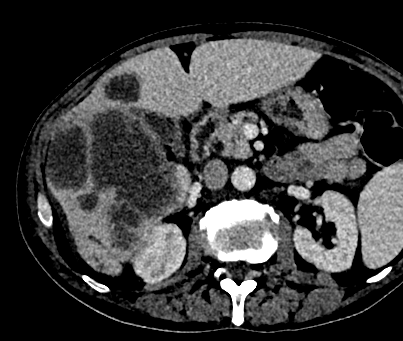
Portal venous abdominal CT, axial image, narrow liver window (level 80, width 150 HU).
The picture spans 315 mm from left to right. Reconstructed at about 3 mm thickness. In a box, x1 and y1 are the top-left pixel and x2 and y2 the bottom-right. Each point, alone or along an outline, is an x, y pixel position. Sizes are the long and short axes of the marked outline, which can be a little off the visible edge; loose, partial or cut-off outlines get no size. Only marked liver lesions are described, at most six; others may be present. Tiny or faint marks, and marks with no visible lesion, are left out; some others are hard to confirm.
- Findings: This slice shows four marked areas, which belong to three liver lesions. (1a) Lobulated hypoattenuating, poorly enhancing part, 117 by 88 mm overall, mainly in the right lobe, within x1=44 y1=109 x2=179 y2=250. (2) 29 by 24 mm hypoattenuating lesion mostly in the right hepatic lobe, within x1=104 y1=73 x2=139 y2=103. (1b) 17 by 15 mm rounded hypoattenuating part in the right hepatic lobe, within x1=78 y1=193 x2=98 y2=210. (3) Hypoattenuating focal lesion in the right liver lobe, toward the back, subcapsular, at (101, 267).
- Appearance: Part 1a is hypoattenuating to the liver parenchyma by about 45 HU (35 versus 80 HU). It may consist of adjoining lesions.
- Impression: Multiple liver lesions in the right lobe, up to 11.7 cm here. All are hypoattenuating to the liver.